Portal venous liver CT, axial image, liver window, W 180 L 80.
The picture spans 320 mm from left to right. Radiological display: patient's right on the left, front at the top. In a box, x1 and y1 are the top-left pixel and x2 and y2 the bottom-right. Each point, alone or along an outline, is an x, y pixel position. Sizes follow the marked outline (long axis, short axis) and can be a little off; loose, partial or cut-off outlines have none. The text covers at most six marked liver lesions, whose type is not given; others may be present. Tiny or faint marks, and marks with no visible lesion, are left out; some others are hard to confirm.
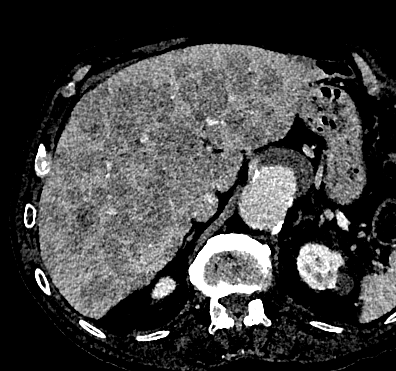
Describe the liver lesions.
This slice shows at least five marked areas that join into one lesion outside it. (1a) Large hypoattenuating part, in the liver, at (119, 117). (1b) 5.1 x 2.8 cm ovoid hypoattenuating part in the left lobe, within x1=226 y1=51 x2=281 y2=95. (1c) Slightly hypoattenuating part, in the left hepatic lobe, at (250, 134). (1d) Slightly hypoattenuating part, in the right hepatic lobe, at (50, 249). (1e) Hypoattenuating part, in the right hepatic lobe, posteriorly, at (143, 278).
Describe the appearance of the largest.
Part 1a measures about 70 HU against about 90 HU in the liver around it. It could be a cluster of lesions or two adjacent lesions that have merged.